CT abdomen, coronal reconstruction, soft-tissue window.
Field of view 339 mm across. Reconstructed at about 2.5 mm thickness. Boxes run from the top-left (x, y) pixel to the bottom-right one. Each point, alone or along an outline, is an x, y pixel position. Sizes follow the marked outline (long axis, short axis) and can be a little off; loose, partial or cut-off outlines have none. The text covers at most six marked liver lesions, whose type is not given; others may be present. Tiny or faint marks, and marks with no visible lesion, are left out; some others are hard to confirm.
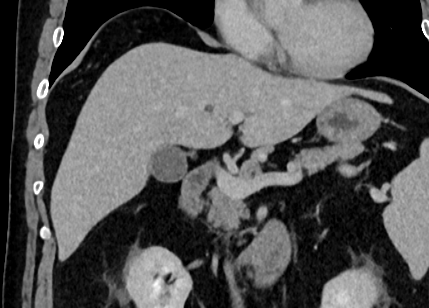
Findings: There is a hypoattenuating focal lesion in the liver, measuring about 0.8 cm. It is too small to characterize. Its edge follows 207,104 213,106 213,111 211,113 205,111 204,109 204,106.
Conclusion: Hypoattenuating focal lesion in the liver, up to 8 mm here.